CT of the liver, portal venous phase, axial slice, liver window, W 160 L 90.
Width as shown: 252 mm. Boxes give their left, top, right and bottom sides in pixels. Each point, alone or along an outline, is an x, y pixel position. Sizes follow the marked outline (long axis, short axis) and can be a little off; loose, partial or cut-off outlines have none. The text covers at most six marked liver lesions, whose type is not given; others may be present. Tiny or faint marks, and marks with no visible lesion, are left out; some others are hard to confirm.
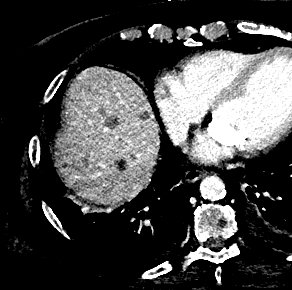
On this image: Five marked liver lesions are seen on this slice. (1) Hypoattenuating lesion, 12 x 11 mm, in the right lobe, outline (111, 115) (116, 116) (118, 119) (118, 123) (113, 127) (110, 127) (105, 124) (106, 118). (2) 10 x 9 mm rounded hypoattenuating lesion in the right lobe, outline (118, 160) (125, 161) (126, 166) (124, 169) (120, 170) (117, 167) (116, 162). (3) Hypoattenuating focal lesion, 10 x 8 mm, in the liver, outline (144, 111) (148, 112) (149, 117) (146, 119) (141, 119) (139, 117) (139, 114). (4) Hypoattenuating lesion in the right liver lobe, at (85, 161). It is larger on the slices below. (5) Hypoattenuating lesion in the right hepatic lobe, at (102, 110). Lesion 1 is hypoattenuating to the liver parenchyma by about 45 HU (70 versus 115 HU).
IMPRESSION: Multiple liver lesions, up to 1.2 cm here. All are hypoattenuating to the liver.